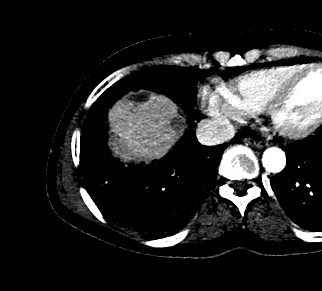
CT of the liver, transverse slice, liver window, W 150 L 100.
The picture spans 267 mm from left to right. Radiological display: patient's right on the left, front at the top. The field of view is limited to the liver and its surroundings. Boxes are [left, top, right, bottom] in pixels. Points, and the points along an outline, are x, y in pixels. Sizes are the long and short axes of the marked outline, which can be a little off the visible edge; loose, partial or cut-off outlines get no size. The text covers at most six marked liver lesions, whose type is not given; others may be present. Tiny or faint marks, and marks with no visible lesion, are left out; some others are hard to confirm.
Description: Two marked liver lesions are seen on this slice. (1) Hypoattenuating lesion, 1.7 x 1.2 cm, in the right liver lobe, toward the front, within [130, 90, 149, 104]. (2) Round hypoattenuating lesion in the right hepatic lobe, at (177, 123). This slice passes near its upper end. Lesion 1 is hypoattenuating to the liver parenchyma by about 60 HU (40 versus 100 HU).
IMPRESSION: Multiple liver lesions in the right lobe, up to 1.7 cm here.